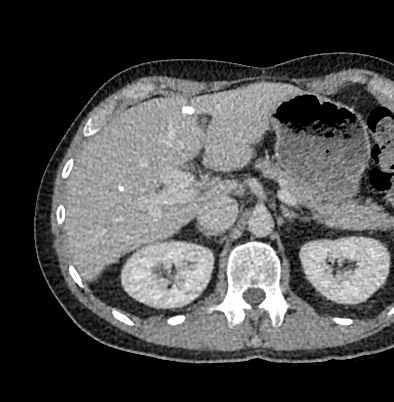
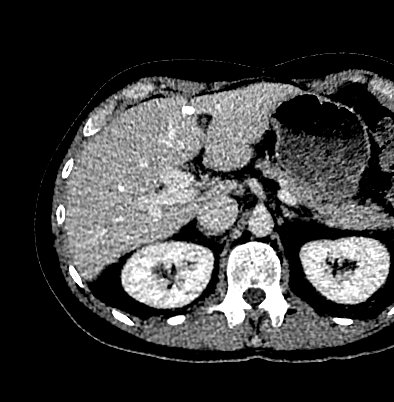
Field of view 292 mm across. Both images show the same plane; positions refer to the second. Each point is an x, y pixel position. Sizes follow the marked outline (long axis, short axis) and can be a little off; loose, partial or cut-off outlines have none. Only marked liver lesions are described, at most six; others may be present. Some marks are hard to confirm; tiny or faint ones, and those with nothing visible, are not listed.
Abdominal CT with intravenous contrast, portal venous phase, axial slice, soft-tissue window, then liver window.
FINDINGS: Markedly hyperattenuating focal lesion in the liver, about 5 mm. It is too small to characterize. A markedly hyperattenuating focus of over 500 HU lies within it. Position: (187, 110).
Summary: Markedly hyperattenuating focal lesion, 5 mm, in the liver.